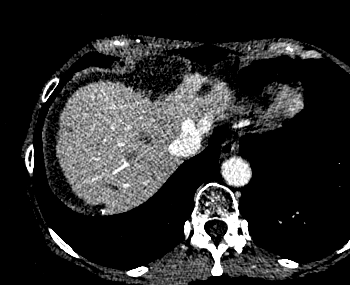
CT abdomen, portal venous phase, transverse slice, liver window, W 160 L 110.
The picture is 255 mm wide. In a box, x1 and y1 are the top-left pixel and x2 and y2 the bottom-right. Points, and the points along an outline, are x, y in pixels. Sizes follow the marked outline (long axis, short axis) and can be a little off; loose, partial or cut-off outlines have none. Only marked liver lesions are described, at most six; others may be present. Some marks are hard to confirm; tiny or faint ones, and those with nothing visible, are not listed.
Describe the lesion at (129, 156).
Hypoattenuating lesion in the right lobe.
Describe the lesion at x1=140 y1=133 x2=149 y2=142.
Hypoattenuating lesion in the right liver lobe, about 0.9 x 0.6 cm. At this size it is too small to characterize.
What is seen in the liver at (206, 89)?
Hypoattenuating, poorly enhancing lesion in the left hepatic lobe. It is larger on the slices below. It measures about 55 HU against about 120 HU in the liver around it. It is well defined.